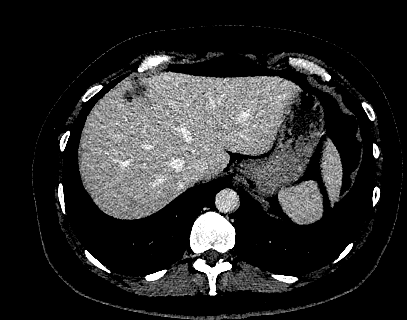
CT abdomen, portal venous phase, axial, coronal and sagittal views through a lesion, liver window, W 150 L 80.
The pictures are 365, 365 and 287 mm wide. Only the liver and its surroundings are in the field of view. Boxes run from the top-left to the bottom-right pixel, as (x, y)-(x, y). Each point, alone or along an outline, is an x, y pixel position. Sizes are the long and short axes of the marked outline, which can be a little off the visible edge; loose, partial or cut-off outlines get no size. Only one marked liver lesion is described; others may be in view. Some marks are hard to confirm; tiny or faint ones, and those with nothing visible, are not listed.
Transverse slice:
There is a hypoattenuating, poorly enhancing lesion in the liver, measuring about 23 x 18 mm. It is hypoattenuating to the liver parenchyma by about 40 HU (50 versus 90 HU). Location on the image: (124, 80)-(147, 101).
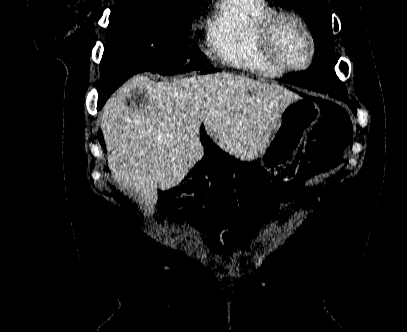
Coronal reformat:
22 x 19 mm. Its bounding box is (125, 88)-(147, 107).
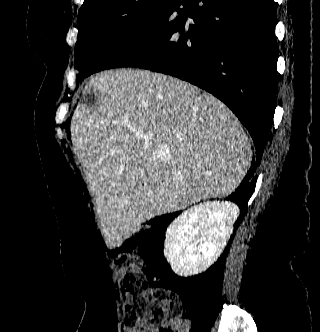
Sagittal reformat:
20 x 16 mm. It lies within (80, 88)-(100, 107).
IMPRESSION: The lesion spans 22 mm transverse, 20 mm anteroposterior and 18 mm craniocaudal, volume about 3.4 mL.